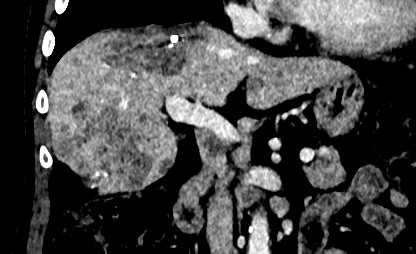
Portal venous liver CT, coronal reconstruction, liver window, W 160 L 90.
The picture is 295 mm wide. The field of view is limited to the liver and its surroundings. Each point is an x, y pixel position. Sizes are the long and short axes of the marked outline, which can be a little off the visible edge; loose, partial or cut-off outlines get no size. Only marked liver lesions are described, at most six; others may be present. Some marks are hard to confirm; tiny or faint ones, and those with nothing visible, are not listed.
Description: This plane shows four marked areas, which belong to three liver lesions. (1a) Large lobulated hypoattenuating part, in the right hepatic lobe, at (112, 153). (2) 74 by 37 mm hypoattenuating mass lesion in the liver, abutting the liver capsule, at (157, 49). (3) Hypoattenuating focal lesion, 13 by 10 mm, in the liver, at (255, 84). (1b) 11 by 8 mm ovoid hypoattenuating part in the liver, subcapsular, at (164, 165). Part 1a is hypoattenuating to the liver parenchyma by about 20 HU (85 versus 105 HU). It enhances unevenly, from about 55 to 110 HU. It could be a cluster of lesions or two adjacent lesions that have merged.
Impression: Multiple liver lesions. All are hypoattenuating to the liver.